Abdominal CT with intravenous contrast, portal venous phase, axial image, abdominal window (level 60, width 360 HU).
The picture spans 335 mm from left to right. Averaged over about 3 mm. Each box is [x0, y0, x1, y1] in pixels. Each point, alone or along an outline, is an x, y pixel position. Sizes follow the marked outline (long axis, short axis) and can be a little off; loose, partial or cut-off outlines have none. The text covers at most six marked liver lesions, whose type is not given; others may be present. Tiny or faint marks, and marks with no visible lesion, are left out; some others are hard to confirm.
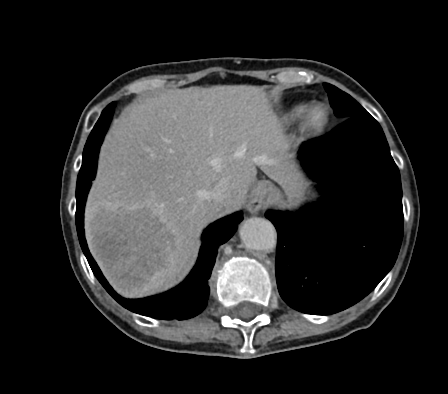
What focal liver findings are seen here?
This slice shows a round hypoattenuating lesion in the right lobe, about 66 x 57 mm.
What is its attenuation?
It measures about 60 HU against about 90 HU in the liver around it.
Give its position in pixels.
Its edge follows 140,209 148,210 160,220 172,235 172,246 168,251 167,260 163,267 157,270 150,277 149,280 138,290 134,292 125,292 119,289 113,283 111,278 103,268 102,258 93,241 90,220 95,214 100,211 132,212.